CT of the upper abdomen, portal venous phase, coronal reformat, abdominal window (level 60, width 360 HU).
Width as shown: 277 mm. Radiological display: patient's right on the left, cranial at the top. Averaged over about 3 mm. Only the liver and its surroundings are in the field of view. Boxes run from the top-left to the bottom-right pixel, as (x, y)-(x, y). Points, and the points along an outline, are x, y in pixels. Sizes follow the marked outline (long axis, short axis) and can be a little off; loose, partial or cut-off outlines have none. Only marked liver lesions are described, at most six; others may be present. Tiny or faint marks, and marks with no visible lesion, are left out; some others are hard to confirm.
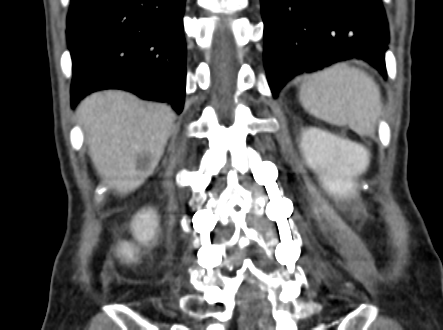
Findings: Rounded hypoattenuating lesion in the right liver lobe, about 1.3 x 1.2 cm. It is hypoattenuating to the liver parenchyma by about 60 HU (40 versus 100 HU). It is well defined. Outline: (140, 152) (147, 152) (151, 155) (152, 161) (150, 167) (146, 170) (138, 170) (135, 167) (135, 157).
IMPRESSION: Rounded hypoattenuating lesion, 1.3 cm, in the right liver lobe.